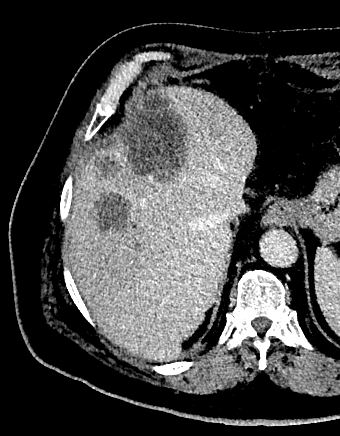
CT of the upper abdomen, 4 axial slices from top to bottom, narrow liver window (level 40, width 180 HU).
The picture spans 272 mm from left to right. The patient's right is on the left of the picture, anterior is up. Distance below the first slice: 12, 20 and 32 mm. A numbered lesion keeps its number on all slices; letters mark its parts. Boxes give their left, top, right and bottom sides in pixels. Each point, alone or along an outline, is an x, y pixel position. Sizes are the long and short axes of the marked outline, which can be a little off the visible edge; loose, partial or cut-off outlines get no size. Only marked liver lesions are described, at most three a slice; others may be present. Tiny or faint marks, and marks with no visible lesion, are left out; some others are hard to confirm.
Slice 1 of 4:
This slice shows three marked areas that join into one lesion outside it. (1a) Oval hypoattenuating part, 74 by 54 mm, in the liver, within left=119, top=91, right=185, bottom=182. (1b) Round hypoattenuating part, 33 by 32 mm, in the right hepatic lobe, within left=92, top=193, right=129, bottom=231. (1c) Hypoattenuating part, 22 by 18 mm, in the right liver lobe, within left=95, top=156, right=122, bottom=177. Part 1a measures about 20 HU against about 70 HU in the liver around it.
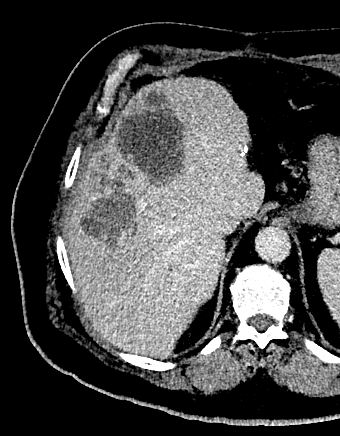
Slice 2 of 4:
This slice shows two marked areas that join into one lesion outside it. (1a) 76 by 55 mm hypoattenuating part in the liver, within left=116, top=91, right=184, bottom=185. (1b) Lobulated hypoattenuating part, 74 by 44 mm overall, in the right hepatic lobe, within left=80, top=153, right=136, bottom=245. Part 1a measures about 15 HU against about 65 HU in the liver around it.
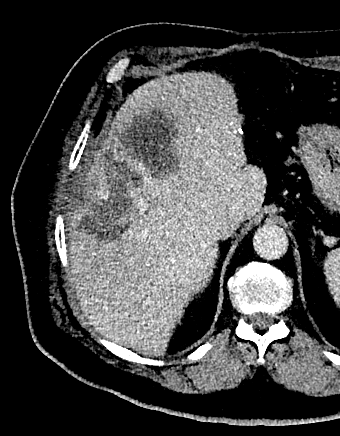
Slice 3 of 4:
This slice shows two marked areas that join into one lesion outside it. (1a) Large lobulated hypoattenuating part in the right liver lobe, at (107, 219). (1b) 57 by 47 mm hypoattenuating part in the liver, within left=119, top=108, right=179, bottom=178. Part 1a is hypoattenuating to the liver parenchyma by about 30 HU (30 versus 60 HU). It may consist of adjoining lesions.
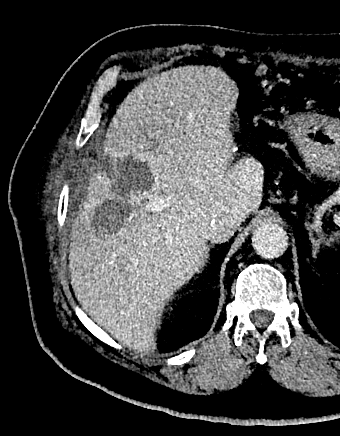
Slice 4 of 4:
(1) A hypoattenuating lesion is seen in the right hepatic lobe; it measures about 70 by 47 mm overall on this slice. It is hypoattenuating to the liver parenchyma by about 40 HU (25 versus 65 HU). It could be a cluster of lesions or two adjacent lesions that have merged. It lies within left=90, top=155, right=153, bottom=234.
Conclusion: Marked liver lesions in the right lobe; areas that are separate on one slice join above or below it.